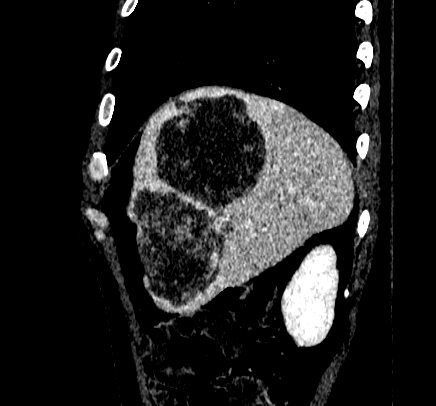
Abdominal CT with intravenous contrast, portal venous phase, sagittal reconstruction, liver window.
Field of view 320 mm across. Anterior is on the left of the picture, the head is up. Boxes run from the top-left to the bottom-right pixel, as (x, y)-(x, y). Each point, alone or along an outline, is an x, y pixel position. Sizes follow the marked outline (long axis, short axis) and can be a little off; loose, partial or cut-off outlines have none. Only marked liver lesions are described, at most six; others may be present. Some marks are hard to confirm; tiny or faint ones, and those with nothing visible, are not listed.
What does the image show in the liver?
This plane shows a large lobulated hypoattenuating mass in the right lobe.
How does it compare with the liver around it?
It is hypoattenuating to the liver parenchyma by about 85 HU (35 versus 120 HU). It is partially enhancing. It could be a cluster of lesions or two adjacent lesions that have merged. Its margin is well defined.
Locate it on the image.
Position: (213, 152).